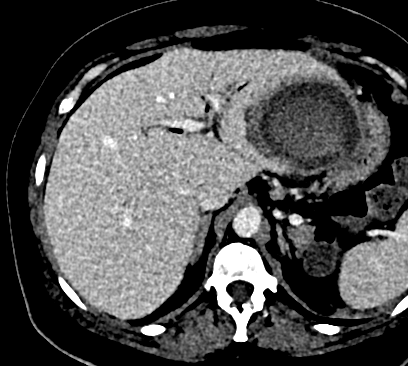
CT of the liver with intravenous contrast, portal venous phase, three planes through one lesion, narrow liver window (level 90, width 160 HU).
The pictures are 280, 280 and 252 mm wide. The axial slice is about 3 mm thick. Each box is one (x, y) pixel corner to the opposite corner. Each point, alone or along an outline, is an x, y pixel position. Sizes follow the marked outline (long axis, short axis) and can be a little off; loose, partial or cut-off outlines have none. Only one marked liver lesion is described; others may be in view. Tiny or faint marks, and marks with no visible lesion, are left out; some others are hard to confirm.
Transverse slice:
This slice shows a hypoattenuating, poorly enhancing lesion mostly in the left hepatic lobe, about 81 x 64 mm. Its attenuation is about 55 HU; the adjacent liver is about 110 HU. Location on the image: (245, 76) to (359, 167).
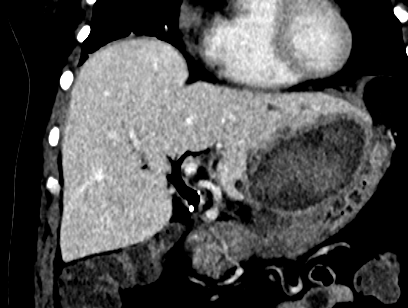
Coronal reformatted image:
101 x 56 mm. Position: (236, 112) to (367, 210).
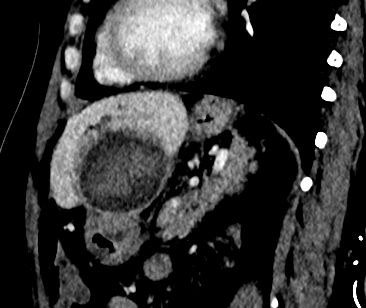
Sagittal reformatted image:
Location on the image: (116, 172).
Conclusion: Hypoattenuating, poorly enhancing lesion mostly in the left hepatic lobe.